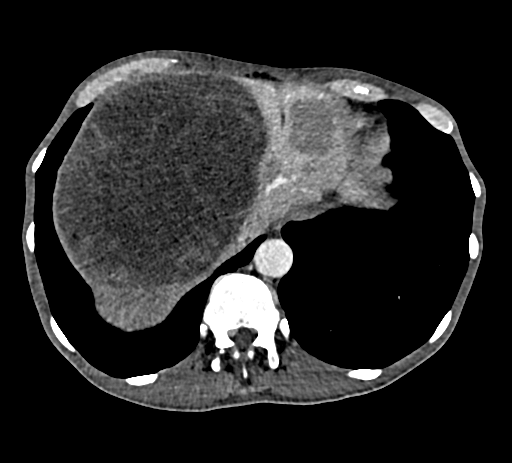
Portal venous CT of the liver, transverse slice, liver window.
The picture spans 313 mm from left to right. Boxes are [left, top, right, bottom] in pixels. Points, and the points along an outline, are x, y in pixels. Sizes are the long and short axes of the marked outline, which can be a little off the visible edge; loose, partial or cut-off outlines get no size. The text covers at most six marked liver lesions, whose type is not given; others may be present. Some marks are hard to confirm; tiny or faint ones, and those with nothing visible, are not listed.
Findings: Two marked liver lesions are seen on this slice. (1) 167 x 116 mm ovoid hypoattenuating mass lesion in the liver, subcapsular, within [60, 73, 284, 330]. (2) Hypoattenuating lesion, in the left liver lobe, at (315, 126). Lesion 1 is hypoattenuating to the liver parenchyma by about 75 HU (40 versus 115 HU). It enhances only in part, measuring from about 20 to 75 HU.
Summary: Multiple liver lesions in both lobes, up to 16.7 cm here.